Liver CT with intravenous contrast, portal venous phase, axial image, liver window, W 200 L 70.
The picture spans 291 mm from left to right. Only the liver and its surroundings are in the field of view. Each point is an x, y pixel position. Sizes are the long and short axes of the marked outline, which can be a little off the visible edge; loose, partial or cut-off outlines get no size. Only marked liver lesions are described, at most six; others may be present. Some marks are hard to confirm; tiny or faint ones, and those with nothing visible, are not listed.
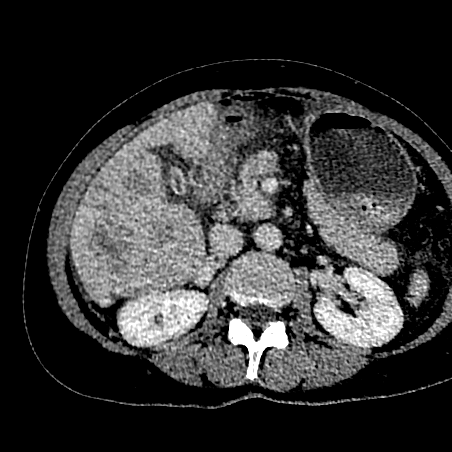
Two marked liver lesions are seen on this slice. (1) Hypoattenuating lesion, in the right hepatic lobe, at (117, 249). (2) Faintly hypoattenuating focal lesion in the right lobe, at (161, 234). Lesion 1 measures about 65 HU against about 90 HU in the liver around it. It enhances only in part, measuring from about 35 to 95 HU.